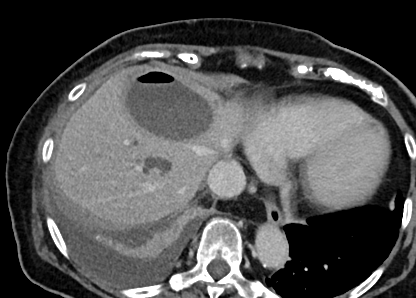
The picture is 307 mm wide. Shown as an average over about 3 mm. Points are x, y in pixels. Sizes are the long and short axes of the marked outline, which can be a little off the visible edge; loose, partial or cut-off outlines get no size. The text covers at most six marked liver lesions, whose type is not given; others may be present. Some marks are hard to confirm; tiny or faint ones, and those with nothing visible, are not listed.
Portal venous abdominal CT, transverse slice, abdominal window (level 60, width 360 HU).
Description: Two marked liver lesions are seen on this slice. (1) 66 x 45 mm oval hypoattenuating focal lesion in the liver, at (158, 102). (2) 19 x 10 mm hypoattenuating lesion in the liver, at (164, 166). Lesion 1 measures about 20 HU against about 85 HU in the liver around it. It is heterogeneous. It is well defined.
Summary: Multiple liver lesions, up to 6.6 cm here.